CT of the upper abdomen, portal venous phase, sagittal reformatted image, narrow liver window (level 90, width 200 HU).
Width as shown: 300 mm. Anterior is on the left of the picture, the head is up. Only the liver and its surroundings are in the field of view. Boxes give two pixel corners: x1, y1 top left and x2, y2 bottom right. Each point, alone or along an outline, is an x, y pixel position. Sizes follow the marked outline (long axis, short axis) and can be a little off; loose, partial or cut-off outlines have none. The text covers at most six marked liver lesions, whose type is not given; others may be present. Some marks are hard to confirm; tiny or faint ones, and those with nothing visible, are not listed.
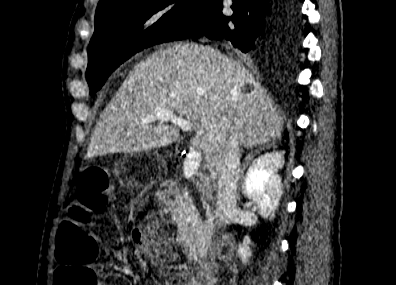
There is an oval poorly enhancing, hypoattenuating lesion in the liver, measuring about 10 by 8 mm. It measures about 50 HU against about 110 HU in the liver around it. Its margin is well defined. Its bounding box is x1=241 y1=83 x2=252 y2=93.